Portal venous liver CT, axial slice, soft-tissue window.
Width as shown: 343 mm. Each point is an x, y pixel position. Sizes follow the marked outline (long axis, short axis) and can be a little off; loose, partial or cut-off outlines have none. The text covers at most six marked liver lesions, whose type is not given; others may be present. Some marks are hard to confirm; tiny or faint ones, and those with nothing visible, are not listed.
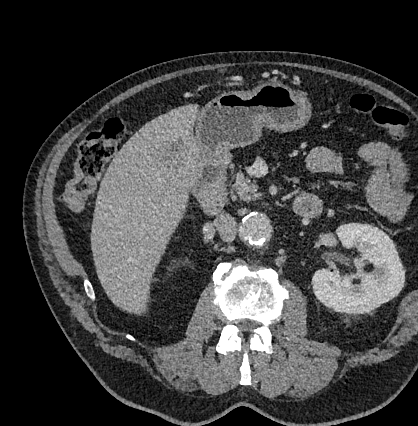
FINDINGS: Hypoattenuating focal lesion in the liver, about 2.4 x 1.9 cm. It measures about 60 HU against about 85 HU in the liver around it.
IMPRESSION: Hypoattenuating focal lesion in the liver, up to 2.4 cm here.